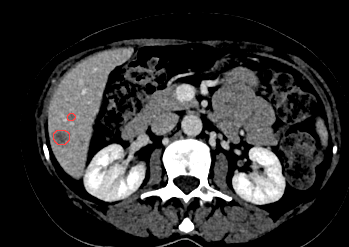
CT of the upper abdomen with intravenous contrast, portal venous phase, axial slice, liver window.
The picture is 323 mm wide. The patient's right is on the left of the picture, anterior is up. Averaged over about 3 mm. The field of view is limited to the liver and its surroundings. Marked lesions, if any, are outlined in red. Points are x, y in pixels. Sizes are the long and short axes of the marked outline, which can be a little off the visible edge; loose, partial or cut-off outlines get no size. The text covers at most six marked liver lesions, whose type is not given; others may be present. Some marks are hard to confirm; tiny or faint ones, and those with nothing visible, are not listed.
Findings: Two marked liver lesions are seen on this slice. (1) 14 by 13 mm round hypoattenuating lesion in the right hepatic lobe, at (61, 137). (2) Hypoattenuating focal lesion, 6 mm, in the right lobe, at (71, 116). At this size, lesion 2 is too small to characterize. Lesion 1's attenuation is about 75 HU; the adjacent liver is about 110 HU.
Impression: Multiple liver lesions in the right lobe, up to 1.4 cm here.